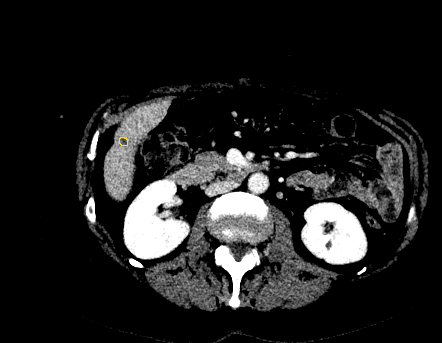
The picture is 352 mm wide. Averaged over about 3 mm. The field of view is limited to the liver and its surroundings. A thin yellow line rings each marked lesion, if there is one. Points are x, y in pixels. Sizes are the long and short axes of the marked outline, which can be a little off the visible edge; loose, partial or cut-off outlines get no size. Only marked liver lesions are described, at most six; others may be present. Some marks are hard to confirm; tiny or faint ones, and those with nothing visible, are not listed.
Liver CT with intravenous contrast, portal venous phase, transverse slice, liver window.
- Findings: A hypoattenuating lesion is seen in the right hepatic lobe; it measures about 7 x 5 mm on this slice. It is too small to characterize.
- Impression: Hypoattenuating lesion, 7 mm, in the right hepatic lobe.